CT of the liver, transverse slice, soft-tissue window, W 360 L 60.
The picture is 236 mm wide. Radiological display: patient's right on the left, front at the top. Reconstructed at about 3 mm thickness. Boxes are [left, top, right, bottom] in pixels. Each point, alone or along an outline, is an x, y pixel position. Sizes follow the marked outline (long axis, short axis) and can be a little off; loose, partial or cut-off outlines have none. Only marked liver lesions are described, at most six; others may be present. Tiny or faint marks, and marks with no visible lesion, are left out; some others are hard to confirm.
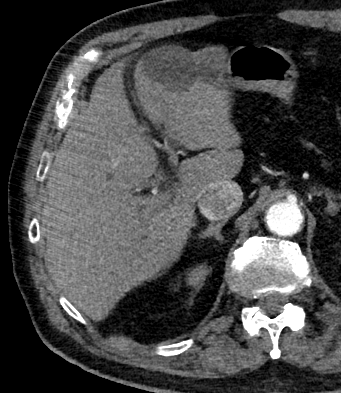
FINDINGS: Two focal liver lesions are marked on this slice. (1) Hypoattenuating lesion in the liver, subcapsular, at (171, 67). (2) Hypoattenuating focal lesion in the right hepatic lobe, at (109, 176). It is larger on the slices below. Lesion 1's attenuation is about 0 HU; the adjacent liver is about 45 HU.
IMPRESSION: Two liver lesions on this slice.